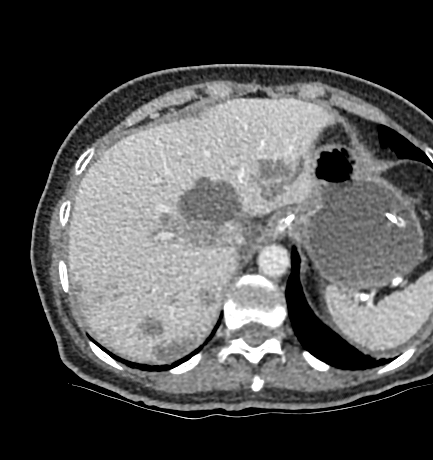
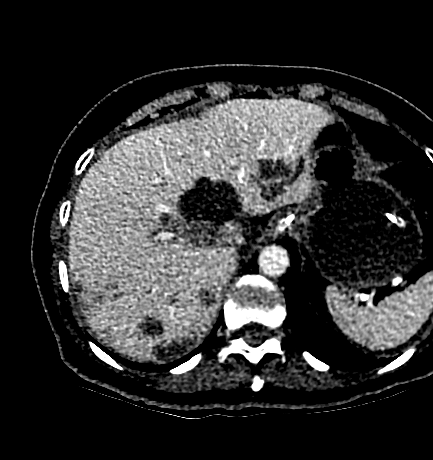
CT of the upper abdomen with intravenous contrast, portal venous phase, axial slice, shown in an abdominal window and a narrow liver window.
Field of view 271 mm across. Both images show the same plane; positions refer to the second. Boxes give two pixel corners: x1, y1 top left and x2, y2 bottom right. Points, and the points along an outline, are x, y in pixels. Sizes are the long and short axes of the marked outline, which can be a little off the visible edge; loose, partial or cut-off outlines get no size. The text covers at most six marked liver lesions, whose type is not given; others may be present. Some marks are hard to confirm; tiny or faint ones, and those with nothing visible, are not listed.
Findings: This slice shows six marked liver lesions. (1) Hypoattenuating mass lesion, in the liver, at (204, 211). (2) Rounded hypoattenuating lesion, 27 x 24 mm, mainly in the left lobe, within x1=257 y1=159 x2=293 y2=200. (3) Hypoattenuating, poorly enhancing lesion in the right lobe, toward the back, subcapsular, at (166, 352). (4) 15 x 12 mm poorly enhancing, hypoattenuating lesion in the right lobe, posteriorly, within x1=140 y1=317 x2=162 y2=336. (5) 12 x 9 mm hypoattenuating focal lesion in the liver, within x1=199 y1=290 x2=215 y2=305. (6) Hypoattenuating focal lesion in the right liver lobe, toward the back, at (114, 288). It is larger on the slices above. Lesion 1 measures about 30 HU against about 130 HU in the liver around it. It is partially enhancing, ranging from about 0 to 85 HU.
Summary: Multiple liver lesions in both lobes. All are hypoattenuating to the liver.